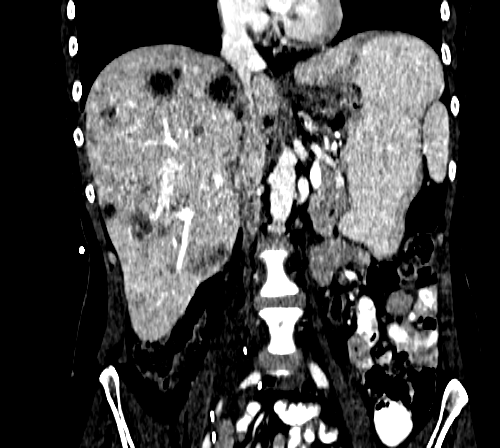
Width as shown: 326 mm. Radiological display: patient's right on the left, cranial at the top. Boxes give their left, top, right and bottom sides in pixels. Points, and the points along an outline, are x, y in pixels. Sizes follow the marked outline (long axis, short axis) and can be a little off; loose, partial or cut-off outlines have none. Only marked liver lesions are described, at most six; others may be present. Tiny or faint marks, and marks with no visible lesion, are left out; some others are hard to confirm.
CT of the liver with intravenous contrast, portal venous phase, coronal reformat, liver window, W 160 L 120.
- Findings: There are at least seven marked areas on this plane; they are parts of at least six liver lesions. (1) Lobulated hypoattenuating mass lesion, 36 x 23 mm overall, in the liver, outline (223, 69) (231, 69) (238, 78) (240, 98) (247, 110) (247, 114) (244, 119) (236, 119) (231, 107) (216, 105) (216, 103) (212, 102) (207, 96) (206, 90) (210, 80) (219, 74). (2) 24 x 18 mm poorly enhancing, hypoattenuating focal lesion in the right liver lobe, outline (169, 69) (179, 69) (180, 71) (180, 75) (176, 80) (172, 93) (169, 93) (168, 96) (155, 96) (155, 94) (149, 89) (149, 78) (151, 74) (153, 71) (168, 71). (3a) Hypoattenuating part mostly in the right hepatic lobe, at (215, 255). Only its margin lies in this plane. (3b) Hypoattenuating part in the right lobe, at (142, 225). Only its margin lies in this plane. (4) Rounded hypoattenuating lesion, 10 x 9 mm, in the right lobe, outline (108, 202) (110, 205) (115, 207) (115, 213) (111, 217) (106, 217) (102, 213) (102, 207) (107, 205). (5) Hypoattenuating focal lesion, in the right liver lobe, at (111, 115). Only its margin lies in this plane.
- Appearance: Lesion 1's attenuation is about 50 HU; the adjacent liver is about 140 HU. It is partially enhancing. Its outline is notched, as when neighboring lesions touch.
- Impression: Multiple liver lesions, up to 3.6 cm here. All are hypoattenuating to the liver.